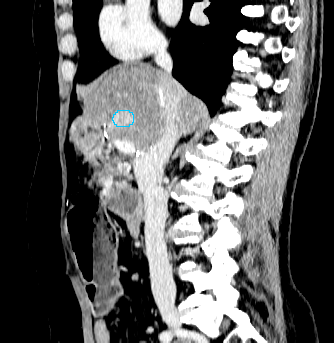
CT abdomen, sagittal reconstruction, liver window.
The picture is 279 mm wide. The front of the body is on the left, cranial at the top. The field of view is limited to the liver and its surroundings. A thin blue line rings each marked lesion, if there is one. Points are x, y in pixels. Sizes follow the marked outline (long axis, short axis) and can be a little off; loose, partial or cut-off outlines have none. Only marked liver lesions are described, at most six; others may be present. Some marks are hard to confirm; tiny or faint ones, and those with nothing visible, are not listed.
Findings: Hyperattenuating focal lesion in the left liver lobe, about 17 by 13 mm. Its attenuation is about 95 HU; the adjacent liver is about 65 HU.
Impression: Hyperattenuating focal lesion in the left liver lobe, 1.7 cm on this plane.